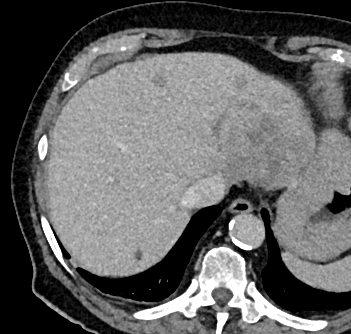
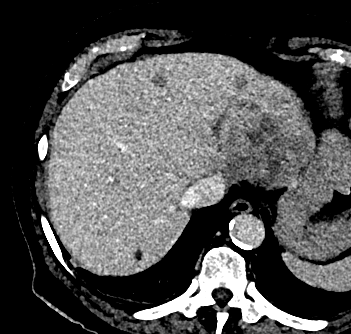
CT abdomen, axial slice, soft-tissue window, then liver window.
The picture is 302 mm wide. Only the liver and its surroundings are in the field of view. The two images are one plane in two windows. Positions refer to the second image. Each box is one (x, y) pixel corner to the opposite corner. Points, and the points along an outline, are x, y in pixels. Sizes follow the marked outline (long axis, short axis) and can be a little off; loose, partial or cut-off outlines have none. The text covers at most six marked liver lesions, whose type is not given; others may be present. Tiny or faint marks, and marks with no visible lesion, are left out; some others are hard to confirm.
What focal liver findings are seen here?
Four focal liver lesions are marked on this slice. (1) Large hypoattenuating lesion in the left liver lobe, at (251, 141). (2) Rounded hypoattenuating focal lesion, 13 by 13 mm, in the left lobe, outline 158,72 162,73 166,79 166,83 163,86 157,86 152,81 153,76. (3) Hypoattenuating focal lesion, 14 by 12 mm, in the left lobe, outline 241,74 244,75 247,80 247,83 243,88 238,89 235,86 234,81 235,77. (4) Hypoattenuating focal lesion, 8 by 6 mm, in the right liver lobe, toward the back, outline 138,250 141,252 140,259 137,259 135,257 135,253. At this size, lesion 4 is too small to characterize.
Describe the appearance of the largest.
Lesion 1 is hypoattenuating to the liver parenchyma by about 20 HU (75 versus 95 HU).